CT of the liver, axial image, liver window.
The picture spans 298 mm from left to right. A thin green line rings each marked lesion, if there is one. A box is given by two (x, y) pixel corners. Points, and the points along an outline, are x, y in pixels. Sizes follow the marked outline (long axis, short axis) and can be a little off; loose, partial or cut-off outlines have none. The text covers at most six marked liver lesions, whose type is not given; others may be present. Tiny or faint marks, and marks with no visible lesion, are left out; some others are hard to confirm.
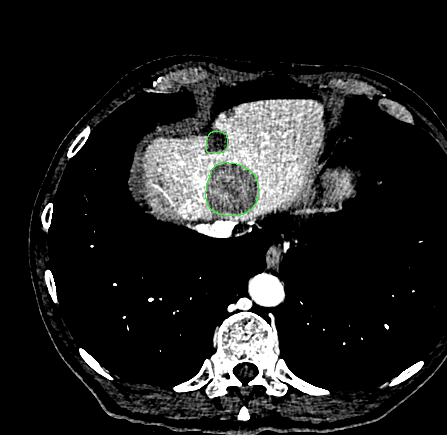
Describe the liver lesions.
This slice shows two marked liver lesions. (1) 36 x 36 mm rounded hypoattenuating lesion mostly in the left hepatic lobe, at (232, 190). (2) Rounded hypoattenuating lesion, 16 x 14 mm, in the left lobe, at (217, 142).
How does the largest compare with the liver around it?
Lesion 1's attenuation is about 100 HU; the adjacent liver is about 155 HU. It is well defined.